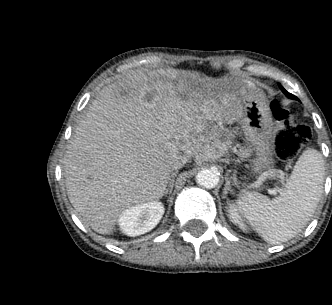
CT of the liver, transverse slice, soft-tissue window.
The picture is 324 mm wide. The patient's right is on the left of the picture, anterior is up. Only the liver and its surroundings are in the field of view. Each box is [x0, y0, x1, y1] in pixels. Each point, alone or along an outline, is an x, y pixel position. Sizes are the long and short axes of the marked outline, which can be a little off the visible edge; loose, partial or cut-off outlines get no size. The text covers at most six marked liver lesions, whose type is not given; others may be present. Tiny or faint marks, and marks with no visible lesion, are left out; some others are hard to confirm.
Description: This slice shows five marked areas, which belong to three liver lesions. (1a) Large hypoattenuating part, in the left liver lobe, at (189, 87). (1b) Hypoattenuating part, in the liver, at (150, 94). (1c) 2.0 x 1.4 cm oval hypoattenuating part in the liver, within [117, 83, 136, 96]. (2) Hypoattenuating lesion in the liver, at (210, 127). It is larger on the slices below. (3) Hypoattenuating focal lesion, 0.5 cm, in the right liver lobe, within [87, 175, 91, 179]. Lesion 3 is too small to characterize. Part 1a is hypoattenuating to the liver parenchyma by about 30 HU (50 versus 80 HU).
Summary: Multiple liver lesions in both lobes. All are hypoattenuating to the liver.